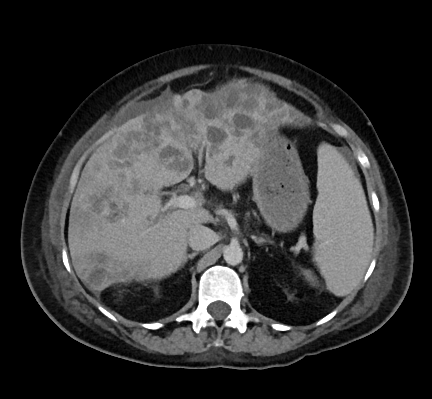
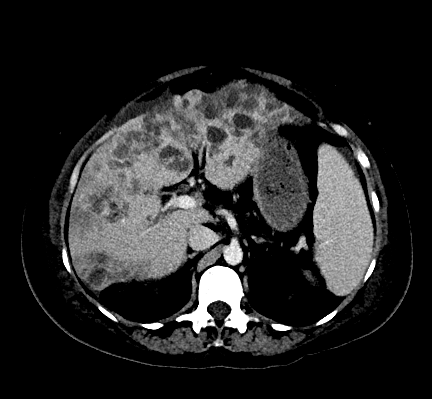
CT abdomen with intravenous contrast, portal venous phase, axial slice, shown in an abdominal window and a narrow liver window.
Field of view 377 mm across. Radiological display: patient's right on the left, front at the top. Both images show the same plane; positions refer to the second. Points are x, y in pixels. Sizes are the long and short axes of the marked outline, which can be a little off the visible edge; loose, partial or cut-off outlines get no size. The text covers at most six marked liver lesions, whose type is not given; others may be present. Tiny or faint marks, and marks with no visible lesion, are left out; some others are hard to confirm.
FINDINGS: There are at least six marked areas on this slice; they are parts of at least two liver lesions. (1a) Large hypoattenuating part, mostly in the left hepatic lobe, at (167, 131). (1b) 46 by 33 mm hypoattenuating part in the right hepatic lobe, toward the back, abutting the liver capsule, at (99, 271). (1c) 41 by 28 mm oval hypoattenuating part in the right liver lobe, at (107, 202). (1d) Rounded hypoattenuating part, 21 by 18 mm, in the left hepatic lobe, at (216, 136). (1e) 12 by 10 mm poorly enhancing, hypoattenuating part in the right liver lobe, at (135, 187). (2) Oval hypoattenuating focal lesion, 10 by 7 mm, in the left liver lobe, at (229, 162). Part 1a is hypoattenuating to the liver parenchyma by about 30 HU (50 versus 80 HU). It is partially enhancing, ranging from about 25 to 80 HU. Its outline is notched, as when neighboring lesions touch.
Summary: Multiple liver lesions in both lobes. All are hypoattenuating to the liver.